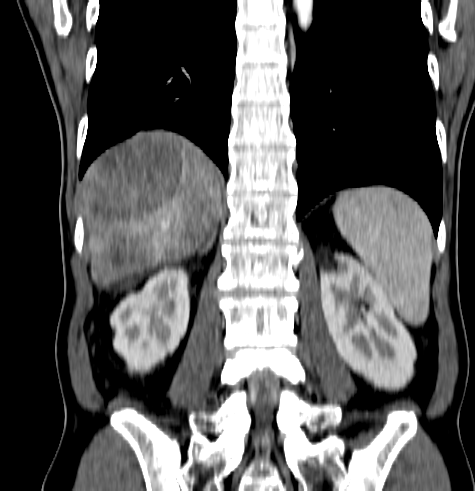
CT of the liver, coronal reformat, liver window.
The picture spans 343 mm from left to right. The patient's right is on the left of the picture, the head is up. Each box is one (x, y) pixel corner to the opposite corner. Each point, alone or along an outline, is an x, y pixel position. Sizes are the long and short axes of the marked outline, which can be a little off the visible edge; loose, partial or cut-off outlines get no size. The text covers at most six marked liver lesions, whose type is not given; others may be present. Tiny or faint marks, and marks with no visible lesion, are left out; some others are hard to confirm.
- Findings: There are three marked areas on this plane; they are parts of two liver lesions. (1a) 8.4 x 5.6 cm ovoid hypoattenuating part in the right hepatic lobe, subcapsular, within (89, 135) to (182, 220). (1b) Faintly hypoattenuating part, mainly in the right lobe, at (201, 220). (2) Hypoattenuating mass, in the right lobe, at (132, 256).
- Appearance: Part 1a is hypoattenuating to the liver parenchyma by about 20 HU (50 versus 70 HU).
- Impression: Multiple liver lesions in the right lobe, up to 8.4 cm here. All are hypoattenuating to the liver.